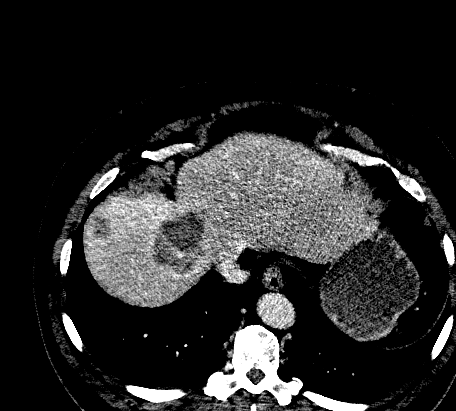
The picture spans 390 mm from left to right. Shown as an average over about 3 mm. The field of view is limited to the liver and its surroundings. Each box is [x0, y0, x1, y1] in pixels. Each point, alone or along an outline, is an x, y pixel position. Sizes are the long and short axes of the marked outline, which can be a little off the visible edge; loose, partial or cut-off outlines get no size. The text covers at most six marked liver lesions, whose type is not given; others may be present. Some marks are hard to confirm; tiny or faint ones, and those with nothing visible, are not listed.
CT abdomen, portal venous phase, axial slice, narrow liver window (level 80, width 150 HU).
Findings: Two marked liver lesions are seen on this slice. (1) Hypoattenuating, poorly enhancing mass lesion, 54 x 42 mm, in the liver, outline 189,212 196,214 202,220 203,231 199,242 201,253 195,257 193,265 189,270 177,271 167,265 160,264 155,261 154,245 160,233 160,227 163,222 172,220 179,215. (2) 20 x 16 mm hypoattenuating lesion in the right liver lobe, outline 95,216 106,219 109,222 110,230 107,235 102,237 95,235 91,223 92,218. Lesion 1's attenuation is about 50 HU; the adjacent liver is about 95 HU.
Summary: Two liver lesions, the largest 5.4 cm on this slice.